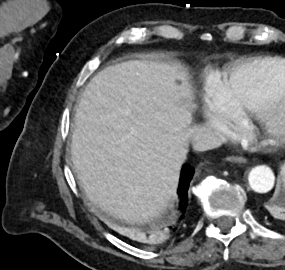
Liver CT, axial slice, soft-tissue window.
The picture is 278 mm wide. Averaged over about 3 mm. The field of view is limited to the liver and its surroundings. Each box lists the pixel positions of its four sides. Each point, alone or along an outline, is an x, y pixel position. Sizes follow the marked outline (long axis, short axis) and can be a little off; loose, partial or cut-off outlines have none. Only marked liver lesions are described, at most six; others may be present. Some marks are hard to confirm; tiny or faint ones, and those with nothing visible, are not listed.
This slice shows a hypoattenuating lesion in the liver, about 7 mm. It is too small to characterize. Location on the image: left=175, top=79, right=181, bottom=85.